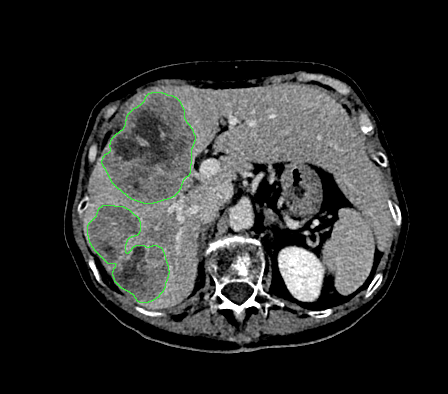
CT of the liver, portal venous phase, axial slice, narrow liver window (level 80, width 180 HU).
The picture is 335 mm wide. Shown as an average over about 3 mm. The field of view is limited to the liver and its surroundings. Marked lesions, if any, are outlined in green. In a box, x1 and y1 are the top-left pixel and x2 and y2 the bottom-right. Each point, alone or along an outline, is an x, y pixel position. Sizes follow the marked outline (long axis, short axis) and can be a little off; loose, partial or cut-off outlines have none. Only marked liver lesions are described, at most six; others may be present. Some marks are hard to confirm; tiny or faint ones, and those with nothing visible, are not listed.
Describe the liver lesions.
Two marked liver lesions are seen on this slice. (1) Hypoattenuating mass, 8.3 x 6.6 cm, in the liver, at (149, 159). (2) Hypoattenuating mass lesion, 7.9 x 4.1 cm overall, in the right hepatic lobe, at (144, 271).
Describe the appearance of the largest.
Lesion 1 measures about 60 HU against about 90 HU in the liver around it. It enhances only in part, measuring from about 25 to 80 HU.